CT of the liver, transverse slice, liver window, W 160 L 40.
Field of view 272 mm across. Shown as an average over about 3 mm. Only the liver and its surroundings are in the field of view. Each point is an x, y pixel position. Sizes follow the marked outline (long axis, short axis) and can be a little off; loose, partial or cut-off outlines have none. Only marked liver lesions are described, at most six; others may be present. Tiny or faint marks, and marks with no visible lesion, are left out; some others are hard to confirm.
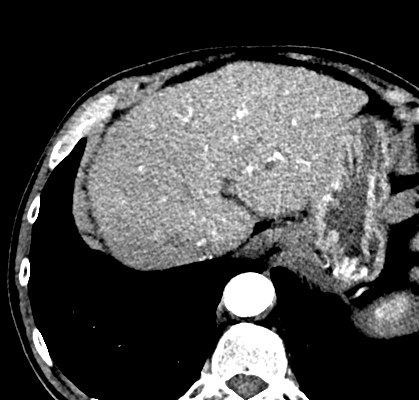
Description: This slice shows a hypoattenuating focal lesion in the left hepatic lobe. It is larger on the slices below. Position: (269, 166).
Impression: Hypoattenuating focal lesion in the left hepatic lobe on this slice.